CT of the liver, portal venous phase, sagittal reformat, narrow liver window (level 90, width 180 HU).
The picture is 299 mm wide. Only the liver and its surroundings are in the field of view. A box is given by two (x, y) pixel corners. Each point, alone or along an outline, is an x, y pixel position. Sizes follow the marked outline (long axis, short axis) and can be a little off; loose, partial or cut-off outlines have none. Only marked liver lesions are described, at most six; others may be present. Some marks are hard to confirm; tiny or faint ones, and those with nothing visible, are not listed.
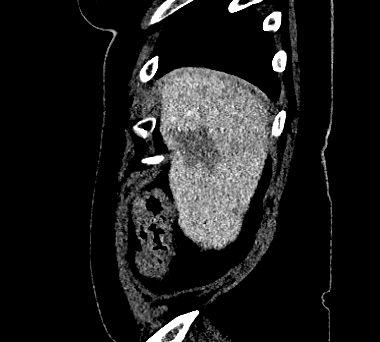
There is a hypoattenuating mass in the right hepatic lobe, measuring about 4.0 x 2.9 cm. It measures about 65 HU against about 105 HU in the liver around it. Position: (178, 126)-(220, 171).